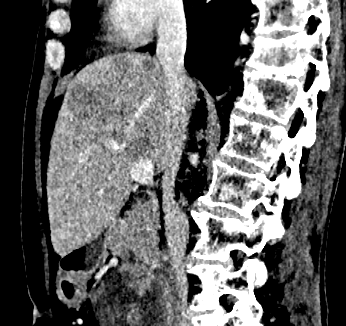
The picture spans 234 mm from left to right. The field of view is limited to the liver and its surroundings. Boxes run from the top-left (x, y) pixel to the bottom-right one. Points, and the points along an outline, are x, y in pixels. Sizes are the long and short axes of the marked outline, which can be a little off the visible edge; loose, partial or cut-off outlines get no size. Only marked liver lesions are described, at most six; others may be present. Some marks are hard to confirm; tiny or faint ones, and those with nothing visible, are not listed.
Portal venous abdominal CT, sagittal reconstruction, narrow liver window (level 80, width 150 HU).
This plane shows at least three marked liver lesions. (1) Hypoattenuating mass lesion in the left hepatic lobe, at (88, 102). Only its margin lies in this plane. (2) Oval hypoattenuating focal lesion, 16 x 11 mm, in the left liver lobe, within (130, 133) to (150, 154). (3) Hypoattenuating lesion in the left lobe, at (148, 64). This plane passes near its edge. Lesion 1's attenuation is about 75 HU; the adjacent liver is about 95 HU.